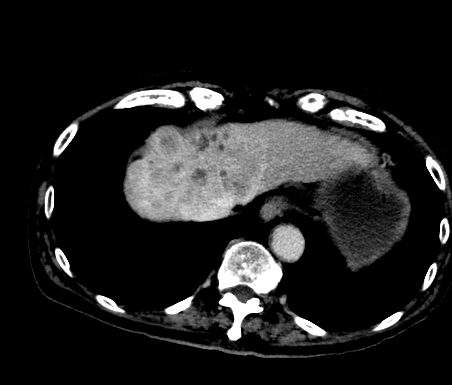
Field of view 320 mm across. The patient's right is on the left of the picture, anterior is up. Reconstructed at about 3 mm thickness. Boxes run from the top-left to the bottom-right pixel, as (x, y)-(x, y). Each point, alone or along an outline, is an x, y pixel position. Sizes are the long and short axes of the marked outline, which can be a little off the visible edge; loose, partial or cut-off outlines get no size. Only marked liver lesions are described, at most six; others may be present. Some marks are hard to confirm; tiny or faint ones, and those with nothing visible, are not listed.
Portal venous abdominal CT, axial image, liver window.
On this image: This slice shows a large mass lesion in the liver. It shows heterogeneous contrast enhancement, from about 70 to 125 HU. Location on the image: (203, 166).
Summary: Large mass lesion in the liver.